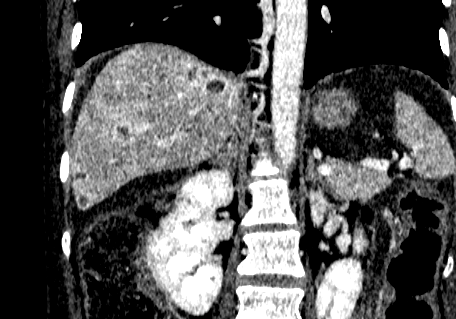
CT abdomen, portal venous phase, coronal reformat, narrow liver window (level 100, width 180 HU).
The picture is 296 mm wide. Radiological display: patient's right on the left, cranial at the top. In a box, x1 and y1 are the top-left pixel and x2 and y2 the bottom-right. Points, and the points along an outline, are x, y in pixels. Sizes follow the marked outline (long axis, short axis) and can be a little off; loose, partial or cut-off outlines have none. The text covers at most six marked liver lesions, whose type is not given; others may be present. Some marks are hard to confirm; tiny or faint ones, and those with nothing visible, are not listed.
Description: At least four marked liver lesions are seen on this plane. (1) 11 by 9 mm hypoattenuating, poorly enhancing focal lesion in the liver, within x1=207 y1=80 x2=223 y2=92. (2) 6 mm hypoattenuating focal lesion in the right lobe, within x1=79 y1=196 x2=87 y2=204. (3) Hypoattenuating lesion, in the right liver lobe, at (122, 131). Only its margin lies in this plane. (4) Hypoattenuating lesion, 6 by 4 mm, in the right hepatic lobe, within x1=75 y1=174 x2=84 y2=179. At this size, lesions 2 and 4 are too small to characterize. Lesion 1 measures about 50 HU against about 120 HU in the liver around it. It is well defined.
Impression: Multiple liver lesions, up to 1.1 cm here. All are hypoattenuating to the liver.